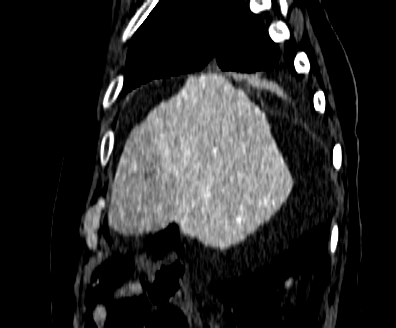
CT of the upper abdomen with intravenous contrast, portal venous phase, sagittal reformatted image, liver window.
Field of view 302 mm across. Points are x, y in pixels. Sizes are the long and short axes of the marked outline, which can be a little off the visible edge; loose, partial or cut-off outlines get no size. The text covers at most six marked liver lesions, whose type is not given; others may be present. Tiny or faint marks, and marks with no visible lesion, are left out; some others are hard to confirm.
Large lobulated faintly hypoattenuating mass in the right lobe. Its attenuation is about 105 HU; the adjacent liver is about 120 HU. Its outline is notched, as when neighboring lesions touch. Location on the image: (147, 186).